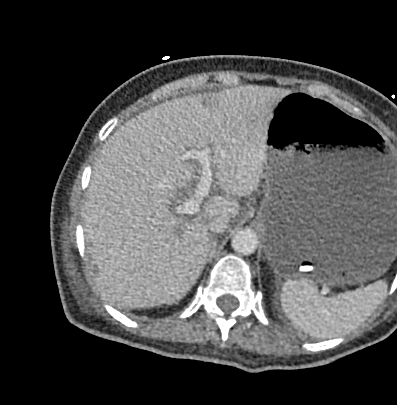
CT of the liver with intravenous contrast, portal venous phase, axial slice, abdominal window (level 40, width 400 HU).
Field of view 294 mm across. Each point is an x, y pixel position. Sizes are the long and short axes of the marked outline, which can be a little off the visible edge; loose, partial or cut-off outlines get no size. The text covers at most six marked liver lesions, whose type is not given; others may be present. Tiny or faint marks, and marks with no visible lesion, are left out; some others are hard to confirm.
Findings: Two focal liver lesions are marked on this slice. (1) Hypoattenuating lesion, in the left liver lobe, at (206, 101). This slice passes near its upper end. (2) Hypoattenuating lesion, 0.7 x 0.5 cm, in the right lobe, toward the back, at (95, 270). Lesion 2 is too small to characterize.
Summary: Multiple liver lesions in both lobes.